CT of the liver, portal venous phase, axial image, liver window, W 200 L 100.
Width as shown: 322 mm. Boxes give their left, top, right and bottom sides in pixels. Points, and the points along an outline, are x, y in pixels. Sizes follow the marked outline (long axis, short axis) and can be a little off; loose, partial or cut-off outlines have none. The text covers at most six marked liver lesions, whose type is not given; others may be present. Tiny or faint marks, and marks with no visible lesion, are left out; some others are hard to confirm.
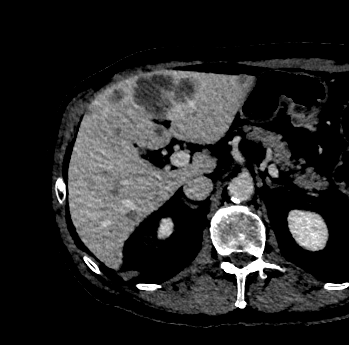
FINDINGS: There are five marked areas on this slice; they are parts of four liver lesions. (1a) Hypoattenuating, poorly enhancing part, 57 by 42 mm, in the liver, outline (149, 73) (166, 74) (171, 76) (176, 82) (181, 79) (189, 79) (194, 84) (193, 96) (191, 98) (187, 98) (183, 101) (174, 101) (172, 103) (172, 106) (165, 115) (162, 117) (155, 116) (148, 113) (141, 105) (136, 102) (134, 97) (134, 89) (137, 79) (140, 76). (1b) Hypoattenuating part, 14 by 11 mm, in the right lobe, toward the front, outline (115, 89) (119, 89) (123, 92) (123, 97) (119, 101) (116, 102) (110, 100) (110, 95). (2) 10 by 8 mm hypoattenuating lesion in the right lobe, outline (129, 211) (134, 211) (136, 213) (136, 216) (134, 219) (130, 219) (126, 216) (126, 214). (3) Hypoattenuating lesion, 7 mm, in the left liver lobe, within left=239, top=75, right=245, bottom=81. (4) Hypoattenuating lesion, 6 mm, in the liver, outline (158, 128) (160, 128) (162, 130) (162, 132) (160, 134) (157, 133) (156, 131). At this size, lesions 3 and 4 are too small to characterize. Part 1a's attenuation is about 55 HU; the adjacent liver is about 110 HU.
IMPRESSION: Multiple liver lesions in both lobes, up to 5.7 cm here. All are hypoattenuating to the liver.